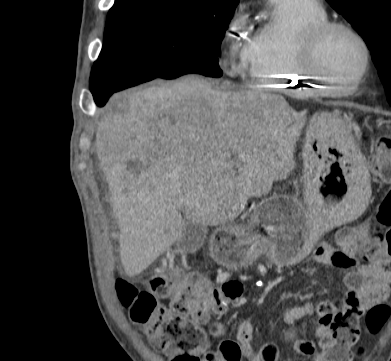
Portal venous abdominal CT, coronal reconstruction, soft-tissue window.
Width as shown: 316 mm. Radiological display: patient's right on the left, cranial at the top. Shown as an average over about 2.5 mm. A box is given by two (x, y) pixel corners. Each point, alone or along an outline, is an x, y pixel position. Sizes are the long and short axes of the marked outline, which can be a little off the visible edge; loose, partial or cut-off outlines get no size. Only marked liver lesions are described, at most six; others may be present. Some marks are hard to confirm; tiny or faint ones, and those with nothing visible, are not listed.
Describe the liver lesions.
At least three marked liver lesions are seen on this plane. (1) Large lobulated mass lesion with heterogeneous contrast enhancement, mostly in the left hepatic lobe, at (203, 127). (2) Hypoattenuating, poorly enhancing lesion, in the right hepatic lobe, at (133, 169). (3) Hypoattenuating focal lesion, in the right lobe, at (123, 106).
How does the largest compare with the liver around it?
Lesion 1 could be a cluster of lesions or two adjacent lesions that have merged.